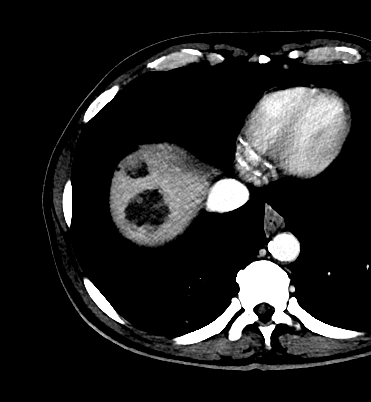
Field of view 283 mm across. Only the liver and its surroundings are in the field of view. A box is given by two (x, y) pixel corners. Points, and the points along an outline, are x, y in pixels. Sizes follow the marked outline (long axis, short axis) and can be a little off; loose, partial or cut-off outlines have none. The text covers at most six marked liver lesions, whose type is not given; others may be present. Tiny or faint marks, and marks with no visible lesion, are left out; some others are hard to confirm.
CT abdomen with intravenous contrast, portal venous phase, transverse slice, liver window, W 150 L 100.
Two marked liver lesions are seen on this slice. (1) Hypoattenuating mass lesion, 34 x 31 mm, in the right hepatic lobe, outline (153, 189) (158, 190) (162, 194) (168, 207) (169, 215) (167, 221) (155, 229) (147, 229) (143, 226) (138, 226) (129, 222) (125, 216) (125, 209) (130, 200) (137, 194) (145, 190). (2) Oval poorly enhancing, hypoattenuating lesion, in the right liver lobe, at (135, 168). This slice passes near its upper end. Lesion 1 measures about 35 HU against about 110 HU in the liver around it. It is well circumscribed.